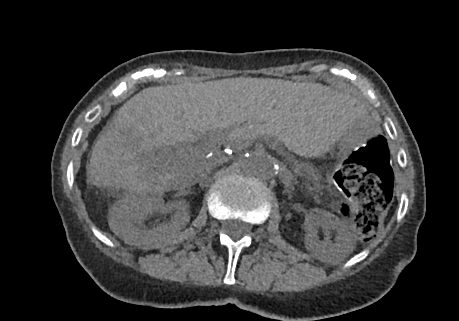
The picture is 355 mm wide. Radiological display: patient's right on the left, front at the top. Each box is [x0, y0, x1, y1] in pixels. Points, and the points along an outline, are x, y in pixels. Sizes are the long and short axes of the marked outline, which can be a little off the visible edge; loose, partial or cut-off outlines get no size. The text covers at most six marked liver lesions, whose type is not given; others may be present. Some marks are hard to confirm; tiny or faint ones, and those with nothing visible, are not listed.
Liver CT, axial slice, abdominal window (level 50, width 400 HU).
A mass lesion is seen mostly in the right hepatic lobe. It is larger on the slices above. It could be a cluster of lesions or two adjacent lesions that have merged. Location on the image: (157, 161).